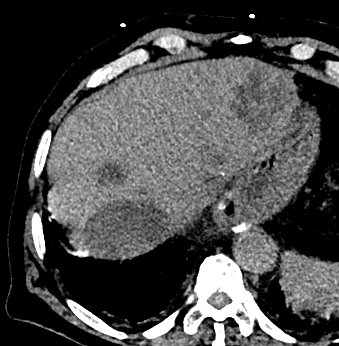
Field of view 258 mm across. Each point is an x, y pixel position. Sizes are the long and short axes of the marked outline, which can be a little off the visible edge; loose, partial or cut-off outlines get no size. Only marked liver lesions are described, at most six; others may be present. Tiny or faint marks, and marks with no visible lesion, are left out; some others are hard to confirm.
CT of the liver, axial slice, narrow liver window (level 40, width 200 HU).
- Findings: Five marked liver lesions are seen on this slice. (1) 65 x 44 mm oval lesion in the right liver lobe, abutting the liver capsule, at (119, 229). (2) Lesion, 52 x 42 mm, in the left lobe, at (256, 100). (3) 24 x 18 mm ovoid lesion in the right lobe, at (109, 172). (4) Lesion in the liver, at (211, 181). (5) Focal lesion, 11 x 9 mm, in the left hepatic lobe, at (217, 160).
- Impression: Multiple liver lesions in both lobes, up to 6.5 cm here.